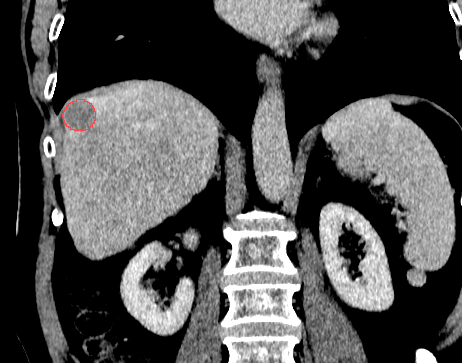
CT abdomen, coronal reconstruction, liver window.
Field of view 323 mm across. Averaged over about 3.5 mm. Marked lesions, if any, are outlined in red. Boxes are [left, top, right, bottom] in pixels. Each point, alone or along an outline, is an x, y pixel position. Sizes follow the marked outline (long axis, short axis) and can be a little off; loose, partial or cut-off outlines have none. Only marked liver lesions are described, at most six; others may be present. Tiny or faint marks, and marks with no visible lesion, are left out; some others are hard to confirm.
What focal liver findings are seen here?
Hypoattenuating lesion in the right lobe, about 2.2 x 2.1 cm.
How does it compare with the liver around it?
It is hypoattenuating to the liver parenchyma by about 20 HU (60 versus 80 HU).